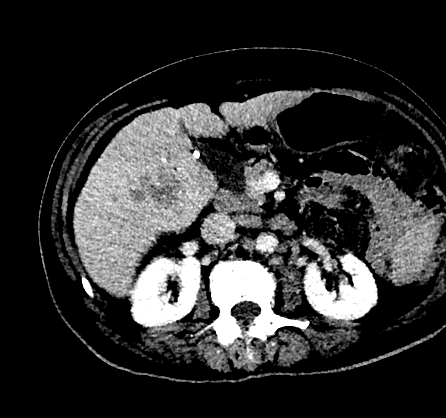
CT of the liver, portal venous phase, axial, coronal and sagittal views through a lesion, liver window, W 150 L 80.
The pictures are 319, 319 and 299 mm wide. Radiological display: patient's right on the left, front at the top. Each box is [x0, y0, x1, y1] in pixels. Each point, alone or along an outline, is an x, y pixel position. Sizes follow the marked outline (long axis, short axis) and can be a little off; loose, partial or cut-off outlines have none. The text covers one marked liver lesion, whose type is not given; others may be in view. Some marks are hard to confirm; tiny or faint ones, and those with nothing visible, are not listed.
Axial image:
Hypoattenuating mass lesion mostly in the right hepatic lobe, about 3.6 x 2.4 cm. Its attenuation is about 80 HU; the adjacent liver is about 110 HU. Its bounding box is [131, 174, 180, 208].
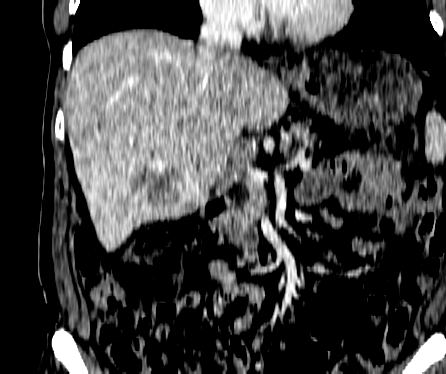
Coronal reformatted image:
3.6 x 2.7 cm. Its bounding box is [131, 168, 180, 205].
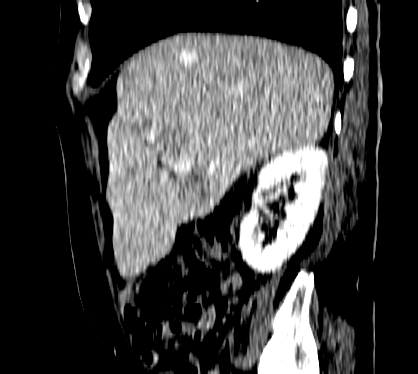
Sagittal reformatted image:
2.8 x 2.5 cm. Position: [174, 171, 209, 205].
Summary: The lesion is 3.7 x 2.6 x 2.8 cm in extent (transverse x anteroposterior x craniocaudal), about 11 mL.